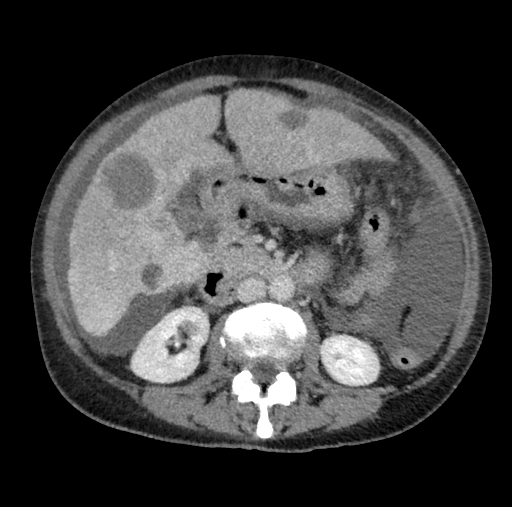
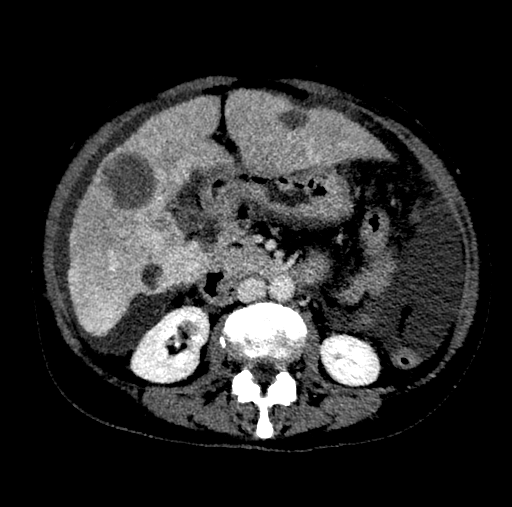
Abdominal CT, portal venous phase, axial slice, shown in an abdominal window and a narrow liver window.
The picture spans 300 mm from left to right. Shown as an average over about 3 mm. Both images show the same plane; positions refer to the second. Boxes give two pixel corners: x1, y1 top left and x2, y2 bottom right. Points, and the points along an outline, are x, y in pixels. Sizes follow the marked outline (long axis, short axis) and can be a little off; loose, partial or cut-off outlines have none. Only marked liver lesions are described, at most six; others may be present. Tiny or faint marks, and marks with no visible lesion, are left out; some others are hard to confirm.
- Findings: Four focal liver lesions are marked on this slice. (1) Poorly enhancing, hypoattenuating mass, 3.5 x 3.1 cm, mainly in the right lobe, outline 120,153 138,155 147,161 153,171 155,179 153,195 146,204 140,207 122,208 117,206 102,185 101,170 104,164 110,158. (2) 1.6 x 1.2 cm oval hypoattenuating lesion in the left lobe, outline 291,109 299,109 305,114 306,121 302,126 290,129 284,126 279,120 279,116 282,113. (3) 1.4 x 1.2 cm rounded hypoattenuating lesion in the right lobe, outline 150,264 157,265 161,269 160,277 154,286 148,286 142,280 142,271. (4) Hypoattenuating lesion, in the liver, at (163, 223).
- Appearance: Lesion 1 measures about 40 HU against about 90 HU in the liver around it.
- Impression: Multiple liver lesions in both lobes, up to 3.5 cm here. All are hypoattenuating to the liver.